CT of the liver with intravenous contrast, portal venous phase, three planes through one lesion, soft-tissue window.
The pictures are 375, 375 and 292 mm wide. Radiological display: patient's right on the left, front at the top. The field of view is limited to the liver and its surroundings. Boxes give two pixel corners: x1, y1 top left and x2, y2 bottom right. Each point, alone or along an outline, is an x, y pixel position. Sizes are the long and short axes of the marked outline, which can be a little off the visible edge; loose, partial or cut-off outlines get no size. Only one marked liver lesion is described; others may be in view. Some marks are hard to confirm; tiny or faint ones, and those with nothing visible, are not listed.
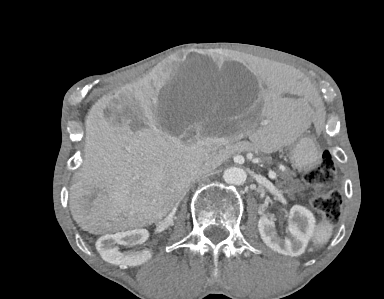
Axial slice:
There is a round poorly enhancing, hypoattenuating lesion mostly in the left hepatic lobe, measuring about 112 by 96 mm. Its attenuation is about 35 HU; the adjacent liver is about 95 HU. Location on the image: x1=152 y1=51 x2=261 y2=144.
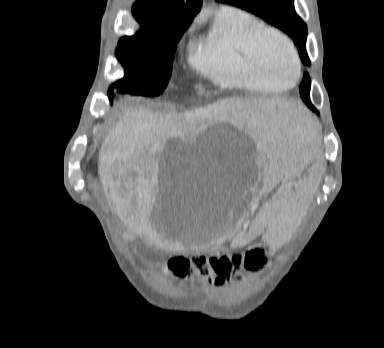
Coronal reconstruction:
Location on the image: (206, 181).
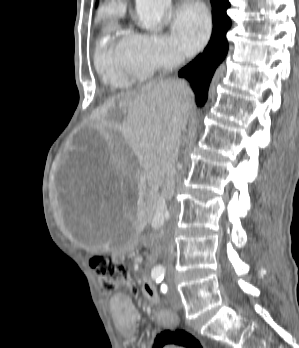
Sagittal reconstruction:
126 by 90 mm. Its bounding box is x1=52 y1=123 x2=141 y2=249.
Impression: Round poorly enhancing, hypoattenuating lesion mostly in the left hepatic lobe.